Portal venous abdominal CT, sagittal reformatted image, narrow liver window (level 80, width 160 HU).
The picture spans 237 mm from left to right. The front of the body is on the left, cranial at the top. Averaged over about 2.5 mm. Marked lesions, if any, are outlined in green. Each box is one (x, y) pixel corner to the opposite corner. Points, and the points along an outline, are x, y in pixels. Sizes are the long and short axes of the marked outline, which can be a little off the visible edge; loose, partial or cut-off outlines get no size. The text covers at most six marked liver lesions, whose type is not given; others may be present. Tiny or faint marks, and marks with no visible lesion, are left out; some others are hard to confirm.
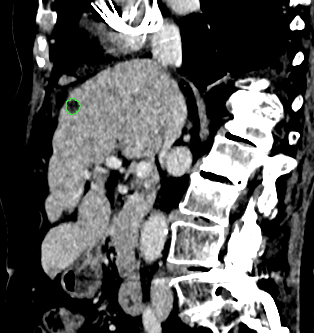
FINDINGS: This plane shows a round hypoattenuating lesion in the left lobe, about 1.1 x 1.0 cm. Its attenuation is about 15 HU; the adjacent liver is about 95 HU. It is well defined.
Summary: Round hypoattenuating lesion in the left lobe, 1.1 cm on this plane.